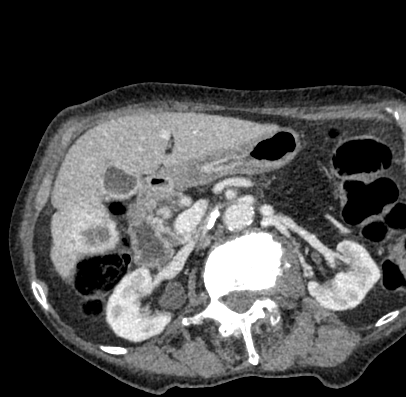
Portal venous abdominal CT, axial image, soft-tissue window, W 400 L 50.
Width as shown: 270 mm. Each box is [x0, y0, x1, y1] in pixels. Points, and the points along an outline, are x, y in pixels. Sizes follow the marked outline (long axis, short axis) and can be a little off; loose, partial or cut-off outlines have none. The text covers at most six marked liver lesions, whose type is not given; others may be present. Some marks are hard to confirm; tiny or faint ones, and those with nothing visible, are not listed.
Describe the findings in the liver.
There is an oval poorly enhancing, hypoattenuating focal lesion in the right hepatic lobe, measuring about 1.9 x 1.4 cm.
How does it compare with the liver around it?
Its attenuation is about 55 HU; the adjacent liver is about 130 HU.
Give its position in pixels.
Location on the image: [81, 224, 109, 245].